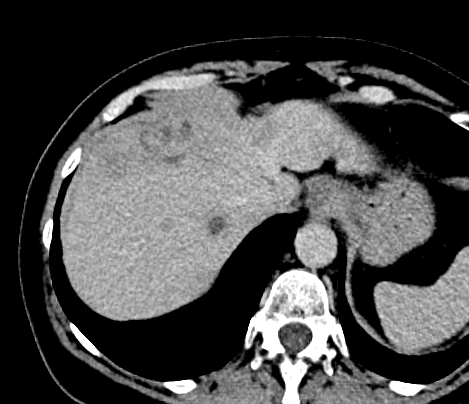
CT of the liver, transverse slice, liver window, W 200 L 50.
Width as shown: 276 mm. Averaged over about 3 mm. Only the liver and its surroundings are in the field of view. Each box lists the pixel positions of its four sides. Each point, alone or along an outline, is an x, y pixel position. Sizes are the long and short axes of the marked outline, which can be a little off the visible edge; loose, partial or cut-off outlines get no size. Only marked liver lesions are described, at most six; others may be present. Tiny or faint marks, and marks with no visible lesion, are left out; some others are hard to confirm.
Description: Two focal liver lesions are marked on this slice. (1) Large heterogeneous lesion, mostly in the right hepatic lobe, at (158, 139). It is larger on the slices below. (2) Hypoattenuating focal lesion, 1.4 x 1.4 cm, in the right hepatic lobe, within left=205, top=213, right=228, bottom=235.
Conclusion: Multiple liver lesions in the right lobe.